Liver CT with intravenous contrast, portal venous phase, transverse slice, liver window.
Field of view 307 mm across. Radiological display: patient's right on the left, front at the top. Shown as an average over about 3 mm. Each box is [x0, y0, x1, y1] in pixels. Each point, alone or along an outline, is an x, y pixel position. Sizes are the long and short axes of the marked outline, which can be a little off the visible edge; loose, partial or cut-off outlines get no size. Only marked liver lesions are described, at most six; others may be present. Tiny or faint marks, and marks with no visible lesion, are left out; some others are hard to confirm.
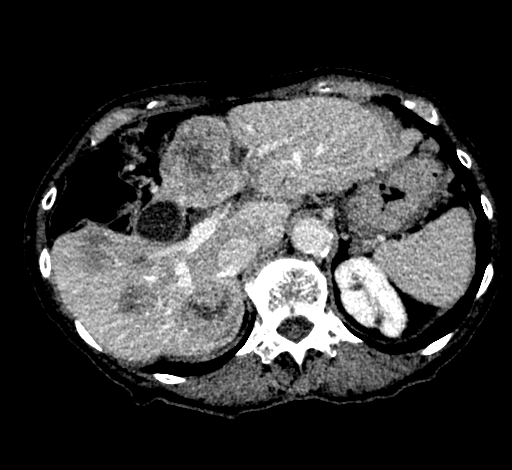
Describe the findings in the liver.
There are four marked areas on this slice; they are parts of three liver lesions. (1) Faintly hypoattenuating lesion, in the liver, at (201, 157). (2) Hypoattenuating lesion mainly in the right lobe, at (217, 314). (3a) Oval hypoattenuating part, 2.4 x 1.8 cm, in the right liver lobe, outline 89,232 100,233 105,236 109,242 106,249 108,257 100,270 92,271 86,269 79,259 79,248 83,237. (3b) 2.3 x 2.0 cm rounded hypoattenuating part in the right liver lobe, outline 127,283 146,284 153,294 151,305 138,313 122,312 120,310 119,300 123,288.
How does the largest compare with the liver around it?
Lesion 1's attenuation is about 90 HU; the adjacent liver is about 105 HU. It enhances unevenly, from about 55 to 115 HU.